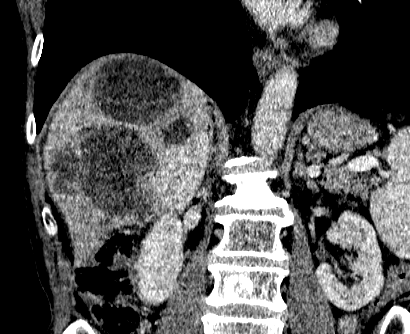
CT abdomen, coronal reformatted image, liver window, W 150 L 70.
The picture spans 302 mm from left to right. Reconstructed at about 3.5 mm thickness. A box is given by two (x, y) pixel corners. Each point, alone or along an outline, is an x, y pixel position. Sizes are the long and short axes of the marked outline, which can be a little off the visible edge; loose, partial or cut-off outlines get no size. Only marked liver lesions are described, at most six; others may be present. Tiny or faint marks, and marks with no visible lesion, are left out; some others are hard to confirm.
FINDINGS: There is a large hypoattenuating mass lesion in the right hepatic lobe. It measures about 30 HU against about 80 HU in the liver around it. It may consist of adjoining lesions. Location on the image: (112, 166).
Impression: Large hypoattenuating mass lesion in the right hepatic lobe on this plane.